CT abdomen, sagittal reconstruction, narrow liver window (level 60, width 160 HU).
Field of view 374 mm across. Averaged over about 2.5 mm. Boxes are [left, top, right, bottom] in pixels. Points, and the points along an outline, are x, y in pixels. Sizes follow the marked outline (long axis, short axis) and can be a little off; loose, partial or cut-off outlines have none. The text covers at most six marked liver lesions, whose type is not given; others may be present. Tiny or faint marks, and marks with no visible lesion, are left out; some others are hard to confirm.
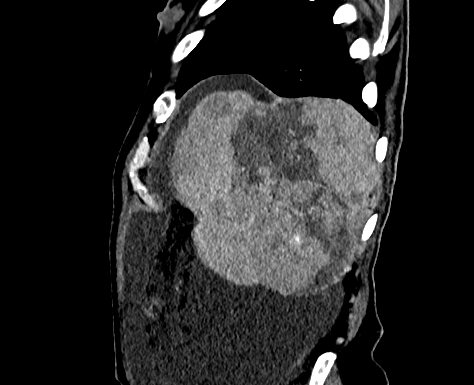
Description: Two marked liver lesions are seen on this plane. (1) Large lesion, in the right hepatic lobe, at (307, 158). (2) 2.4 x 1.5 cm mildly hypoattenuating lesion in the right lobe, within [201, 100, 230, 118].
IMPRESSION: Two liver lesions in the right lobe on this plane.